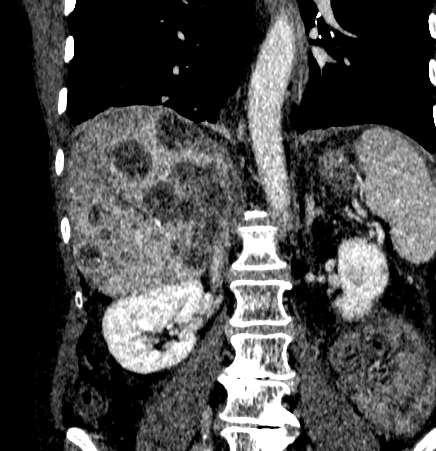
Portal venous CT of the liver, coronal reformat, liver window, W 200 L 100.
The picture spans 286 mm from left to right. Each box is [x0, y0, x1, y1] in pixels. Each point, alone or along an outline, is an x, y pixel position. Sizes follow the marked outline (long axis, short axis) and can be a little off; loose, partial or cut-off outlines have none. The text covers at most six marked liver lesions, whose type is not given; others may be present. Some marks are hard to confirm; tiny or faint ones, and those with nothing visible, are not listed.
Description: There are six marked areas on this plane; they are parts of three liver lesions. (1a) Large lobulated hypoattenuating part, in the liver, at (195, 194). (1b) 33 by 24 mm ovoid poorly enhancing, hypoattenuating part in the right hepatic lobe, within [104, 140, 151, 180]. (1c) Lobulated hypoattenuating part mostly in the right hepatic lobe, abutting the liver capsule, at (187, 136). (2) 18 by 17 mm hypoattenuating, poorly enhancing lesion in the right liver lobe, within [76, 244, 101, 267]. (3a) 15 by 14 mm hypoattenuating part in the right liver lobe, within [88, 204, 108, 225]. (3b) Hypoattenuating part, 9 mm, in the right hepatic lobe, within [100, 227, 112, 240]. Part 1a is hypoattenuating to the liver parenchyma by about 50 HU (60 versus 110 HU). It is partially enhancing, ranging from about 30 to 95 HU. It could be a cluster of lesions or two adjacent lesions that have merged.
IMPRESSION: Multiple liver lesions. All are hypoattenuating to the liver.